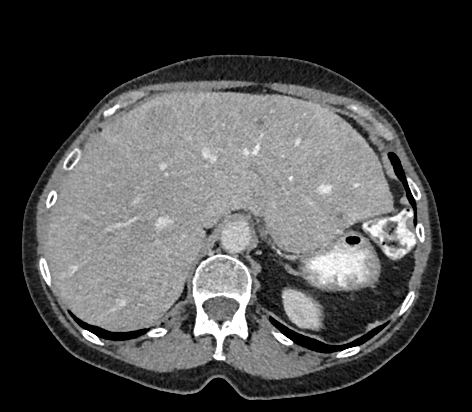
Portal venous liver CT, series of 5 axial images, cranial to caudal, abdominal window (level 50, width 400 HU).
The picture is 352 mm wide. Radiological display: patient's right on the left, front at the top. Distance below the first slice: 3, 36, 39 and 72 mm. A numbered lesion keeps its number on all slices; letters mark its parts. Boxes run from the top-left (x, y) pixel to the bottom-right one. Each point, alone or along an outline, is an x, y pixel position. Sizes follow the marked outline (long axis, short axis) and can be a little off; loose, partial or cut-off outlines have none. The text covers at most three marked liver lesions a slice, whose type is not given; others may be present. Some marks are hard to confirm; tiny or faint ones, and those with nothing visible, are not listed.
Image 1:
Four marked liver lesions are seen on this slice. (1) Slightly hypoattenuating focal lesion, 27 x 23 mm, in the liver, within (140, 105) to (175, 136). (2) Mildly hypoattenuating focal lesion, in the right hepatic lobe, at (141, 231). (3) Hypoattenuating lesion, 6 mm, in the left liver lobe, within (256, 118) to (263, 125). At this size, lesion 3 is too small to characterize. Lesion 1's attenuation is about 85 HU; the adjacent liver is about 100 HU.
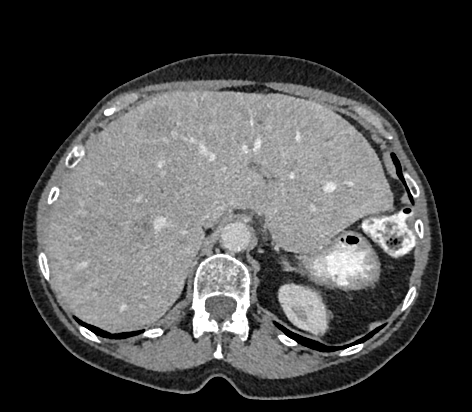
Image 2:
Three focal liver lesions are marked on this slice. (1) 28 x 24 mm rounded mildly hypoattenuating lesion in the liver, within (138, 105) to (175, 137). (2) Hypoattenuating focal lesion in the right lobe, at (141, 231). (3) Hypoattenuating lesion, 5 mm, in the left liver lobe, within (257, 119) to (262, 124). At this size, lesion 3 is too small to characterize. Lesion 1 is hypoattenuating to the liver parenchyma by about 15 HU (85 versus 100 HU).
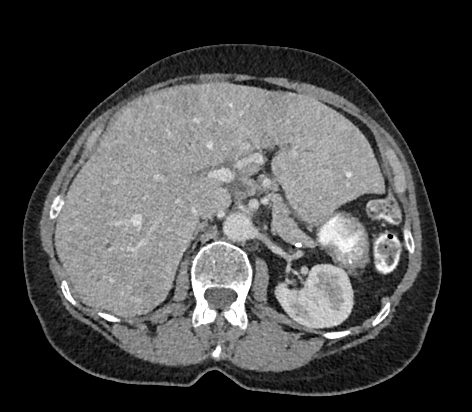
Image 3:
This slice shows at least three marked liver lesions. (4) Mass with heterogeneous contrast enhancement in the right lobe, toward the back, at (150, 285). (5) 25 x 23 mm round faintly hypoattenuating lesion in the left liver lobe, within (170, 88) to (201, 117). (6) Hypoattenuating focal lesion, 3 mm, in the right hepatic lobe, within (106, 244) to (109, 247). Lesion 6 is too small to characterize.
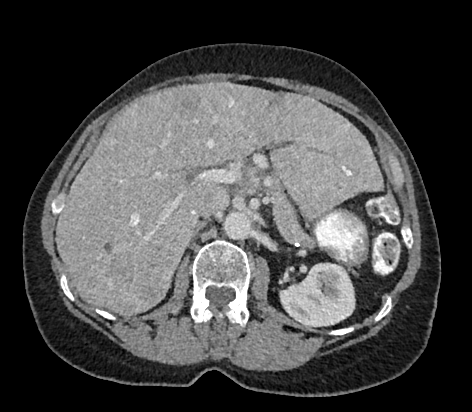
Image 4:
This slice shows at least three marked liver lesions. (4) Mildly hypoattenuating mass lesion in the right lobe, posteriorly, at (150, 286). (5) 26 x 24 mm round mildly hypoattenuating lesion in the left liver lobe, within (170, 88) to (202, 118). (6) Hypoattenuating lesion, 6 mm, in the right hepatic lobe, within (104, 243) to (111, 251). At this size, lesion 6 is too small to characterize. Lesion 4 is hypoattenuating to the liver parenchyma by about 15 HU (85 versus 100 HU). Its outline is notched, as when neighboring lesions touch.
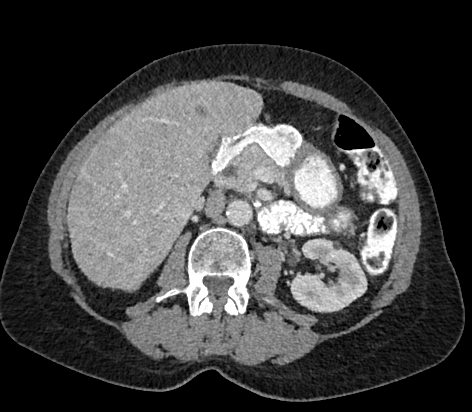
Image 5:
This slice shows at least two marked liver lesions. (7) Mildly hypoattenuating mass lesion mostly in the right hepatic lobe, at (109, 148). (8) 9 x 7 mm hypoattenuating focal lesion in the left liver lobe, within (196, 106) to (205, 115). Lesion 7 is hypoattenuating to the liver parenchyma by about 10 HU (90 versus 100 HU).
IMPRESSION: The scan holds more than 15 marked liver lesions in both lobes.